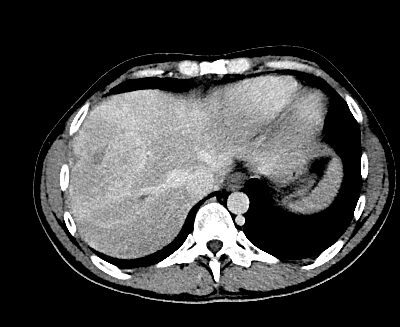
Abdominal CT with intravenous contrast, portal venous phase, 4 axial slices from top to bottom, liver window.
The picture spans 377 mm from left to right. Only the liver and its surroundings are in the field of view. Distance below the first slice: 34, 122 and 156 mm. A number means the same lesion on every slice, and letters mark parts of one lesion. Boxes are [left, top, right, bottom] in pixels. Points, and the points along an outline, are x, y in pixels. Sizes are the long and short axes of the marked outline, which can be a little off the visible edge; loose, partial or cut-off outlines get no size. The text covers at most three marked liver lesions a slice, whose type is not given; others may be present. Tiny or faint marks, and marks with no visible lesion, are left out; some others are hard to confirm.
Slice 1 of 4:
(1) Almost isoattenuating lesion in the right liver lobe. Its attenuation is about 85 HU; the adjacent liver is about 90 HU. Location on the image: (103, 154).
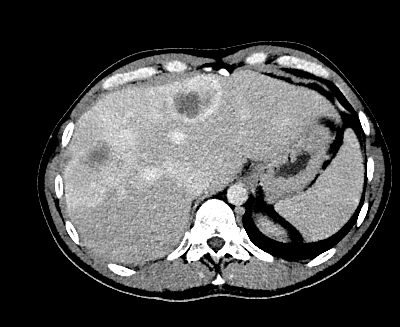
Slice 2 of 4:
Two focal liver lesions are marked on this slice. (1) Lesion with heterogeneous contrast enhancement, in the right liver lobe, at (93, 157). (2) Hypoattenuating lesion, mainly in the left lobe, at (191, 104).
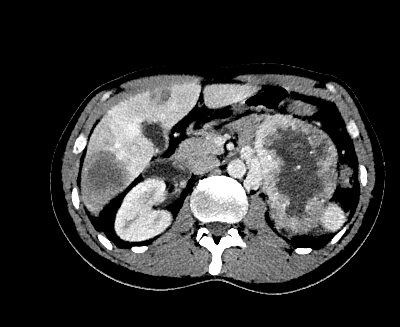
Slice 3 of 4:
Two focal liver lesions are marked on this slice. (3) 45 x 43 mm rounded poorly enhancing, hypoattenuating lesion in the right lobe, within [83, 151, 126, 194]. (4) 20 x 17 mm hypoattenuating focal lesion in the liver, within [150, 88, 170, 104]. Lesion 3's attenuation is about 50 HU; the adjacent liver is about 85 HU.
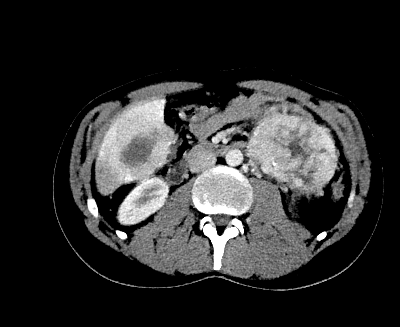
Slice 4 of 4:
(5) A lesion is seen in the right lobe; it measures about 44 x 26 mm on this slice. Location on the image: [120, 130, 159, 167].
IMPRESSION: These slices show five marked liver lesions in both lobes.